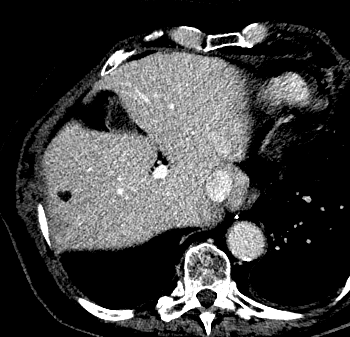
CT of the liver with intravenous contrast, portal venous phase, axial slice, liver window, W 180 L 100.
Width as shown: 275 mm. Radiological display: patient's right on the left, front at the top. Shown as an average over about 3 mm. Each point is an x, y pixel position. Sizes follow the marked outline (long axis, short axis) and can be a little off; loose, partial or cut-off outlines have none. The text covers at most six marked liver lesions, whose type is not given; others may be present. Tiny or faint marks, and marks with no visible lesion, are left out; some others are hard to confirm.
{"findings": "Hypoattenuating lesion in the liver, about 1.1 x 0.9 cm.", "appearance": "It is hypoattenuating to the liver parenchyma by about 105 HU (10 versus 115 HU). It is well defined.", "position": "(65, 196).", "impression": "Hypoattenuating lesion in the liver, up to 1.1 cm here."}